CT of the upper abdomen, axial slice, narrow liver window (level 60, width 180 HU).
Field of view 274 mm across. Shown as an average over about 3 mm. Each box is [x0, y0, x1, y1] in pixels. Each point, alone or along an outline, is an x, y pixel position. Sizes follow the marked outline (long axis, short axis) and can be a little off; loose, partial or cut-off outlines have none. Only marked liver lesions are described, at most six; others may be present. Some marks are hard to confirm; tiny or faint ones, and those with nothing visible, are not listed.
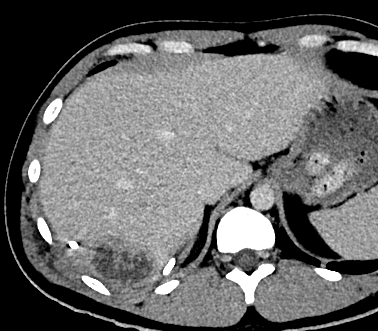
FINDINGS: This slice shows an ovoid hypoattenuating lesion in the right liver lobe, posteriorly, about 4.4 x 3.4 cm. It is hypoattenuating to the liver parenchyma by about 40 HU (35 versus 75 HU). Its outline runs through 111,235 127,239 140,250 146,252 149,255 152,260 152,269 148,275 134,284 124,284 104,279 97,273 92,263 94,254 103,240.
IMPRESSION: Ovoid hypoattenuating lesion in the right liver lobe, 4.4 cm on this slice.